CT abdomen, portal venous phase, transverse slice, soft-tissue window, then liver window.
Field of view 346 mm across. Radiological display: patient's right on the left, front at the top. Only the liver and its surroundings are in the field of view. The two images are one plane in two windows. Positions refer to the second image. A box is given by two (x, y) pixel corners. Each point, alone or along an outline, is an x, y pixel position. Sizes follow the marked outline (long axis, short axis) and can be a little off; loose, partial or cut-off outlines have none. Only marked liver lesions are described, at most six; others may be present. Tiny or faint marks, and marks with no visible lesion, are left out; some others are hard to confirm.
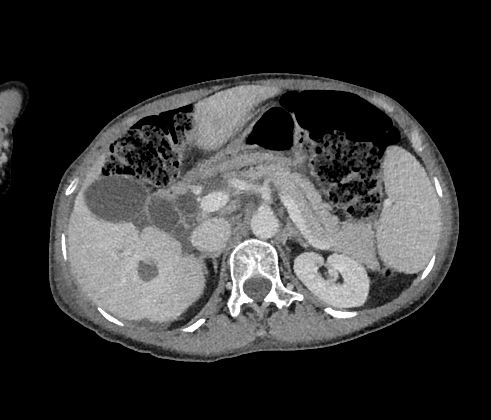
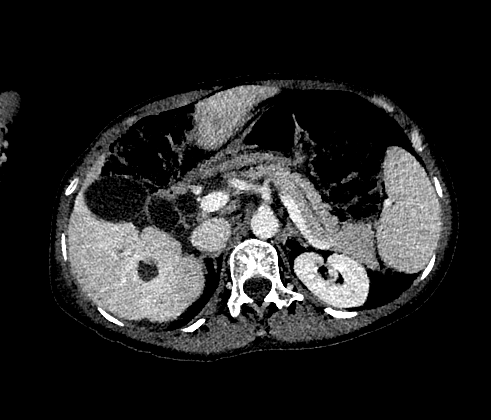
- Findings: Round hypoattenuating lesion in the right liver lobe, toward the back, about 16 by 16 mm.
- Appearance: It measures about 30 HU against about 115 HU in the liver around it. It is well circumscribed.
- Position: (147, 260) (151, 260) (156, 263) (157, 274) (152, 279) (146, 281) (139, 276) (137, 268) (140, 261).
- Impression: Round hypoattenuating lesion, 1.6 cm, in the right liver lobe.